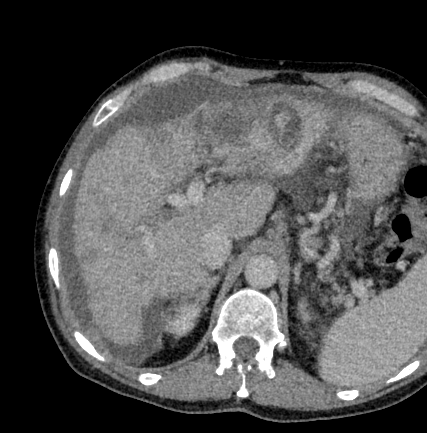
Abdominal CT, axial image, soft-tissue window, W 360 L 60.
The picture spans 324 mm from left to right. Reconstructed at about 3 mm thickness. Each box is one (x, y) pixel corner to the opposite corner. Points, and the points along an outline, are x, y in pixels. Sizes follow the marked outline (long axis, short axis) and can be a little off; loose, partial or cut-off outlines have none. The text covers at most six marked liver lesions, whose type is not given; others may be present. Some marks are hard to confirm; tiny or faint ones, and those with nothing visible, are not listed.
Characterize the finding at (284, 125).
Oval hypoattenuating mass in the left liver lobe, about 3.6 x 2.7 cm. It is hypoattenuating to the liver parenchyma by about 45 HU (35 versus 80 HU). Its attenuation is heterogeneous, from about 5 to 90 HU.
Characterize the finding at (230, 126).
Oval hypoattenuating mass in the left lobe, about 3.6 x 2.7 cm. It measures about 35 HU against about 70 HU in the liver around it.